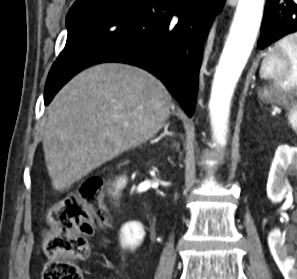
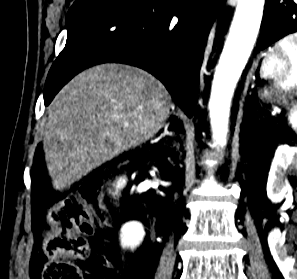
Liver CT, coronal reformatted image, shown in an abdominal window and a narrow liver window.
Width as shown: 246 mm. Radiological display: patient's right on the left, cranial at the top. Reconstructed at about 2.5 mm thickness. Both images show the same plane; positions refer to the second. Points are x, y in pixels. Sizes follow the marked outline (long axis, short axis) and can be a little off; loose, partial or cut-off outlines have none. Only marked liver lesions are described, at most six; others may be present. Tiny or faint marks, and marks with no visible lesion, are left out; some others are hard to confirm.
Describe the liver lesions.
A hypoattenuating focal lesion is seen in the right lobe; it measures about 9 by 7 mm on this plane. It is too small to characterize.
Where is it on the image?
Location on the image: (109, 143).